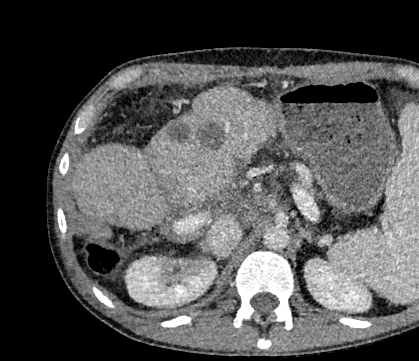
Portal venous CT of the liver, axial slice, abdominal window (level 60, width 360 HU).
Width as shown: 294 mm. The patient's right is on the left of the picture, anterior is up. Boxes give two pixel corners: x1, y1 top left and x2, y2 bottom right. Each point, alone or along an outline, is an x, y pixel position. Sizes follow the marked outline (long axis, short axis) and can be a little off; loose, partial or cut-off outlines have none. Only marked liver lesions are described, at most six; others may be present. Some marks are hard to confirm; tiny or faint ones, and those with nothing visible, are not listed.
Findings: Three marked liver lesions are seen on this slice. (1) 21 x 19 mm rounded hypoattenuating focal lesion in the liver, outline 208,122 213,122 220,125 224,132 222,143 216,149 210,149 202,146 195,135 196,131 202,125. (2) 18 x 16 mm rounded hypoattenuating lesion in the liver, abutting the liver capsule, outline 174,120 180,120 184,122 190,129 190,135 184,142 173,141 167,134 166,128 168,124. (3) Hypoattenuating lesion in the liver, at (239, 163). It is larger on the slices above. Lesion 1 measures about 40 HU against about 95 HU in the liver around it. It is well circumscribed.
IMPRESSION: Multiple liver lesions, up to 2.1 cm here. All are hypoattenuating to the liver.